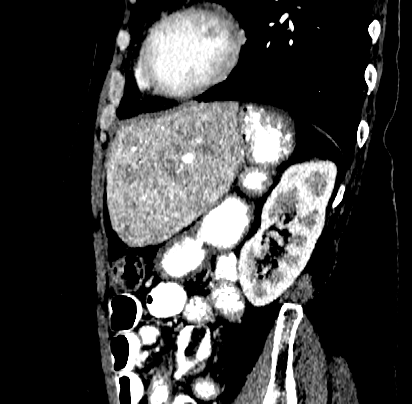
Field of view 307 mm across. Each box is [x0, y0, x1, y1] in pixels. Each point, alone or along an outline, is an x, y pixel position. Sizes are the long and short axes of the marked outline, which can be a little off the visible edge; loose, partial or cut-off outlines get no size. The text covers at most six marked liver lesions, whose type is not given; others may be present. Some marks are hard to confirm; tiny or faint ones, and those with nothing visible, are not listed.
Portal venous abdominal CT, sagittal reformat, narrow liver window (level 80, width 160 HU).
Round hypoattenuating lesion in the left hepatic lobe, about 14 x 13 mm. It measures about 90 HU against about 115 HU in the liver around it. Its outline runs through 126,165 131,165 132,167 135,167 138,171 138,176 133,180 124,180 121,176 121,169.